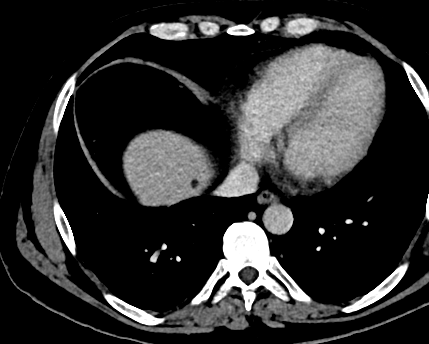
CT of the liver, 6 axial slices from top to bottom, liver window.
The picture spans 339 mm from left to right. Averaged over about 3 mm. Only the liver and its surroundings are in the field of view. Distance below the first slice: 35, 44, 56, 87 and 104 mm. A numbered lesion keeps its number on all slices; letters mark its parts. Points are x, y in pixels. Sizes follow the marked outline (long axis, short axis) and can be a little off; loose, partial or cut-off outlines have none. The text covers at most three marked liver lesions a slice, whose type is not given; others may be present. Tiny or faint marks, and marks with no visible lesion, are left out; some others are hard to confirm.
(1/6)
(1) This slice shows a hypoattenuating lesion in the liver, about 7 mm. It is too small to characterize. Location on the image: (194, 183).
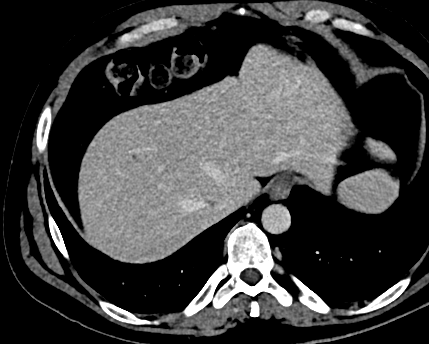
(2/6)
(2) There is a hypoattenuating lesion in the right hepatic lobe, measuring about 3 mm. It is too small to characterize. Location on the image: (134, 156).
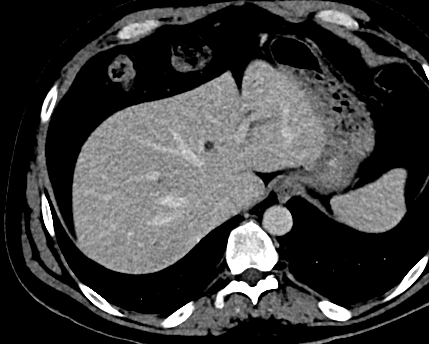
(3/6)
(3) This slice shows a hypoattenuating focal lesion in the liver, about 9 mm. It is too small to characterize. Position: (208, 145).
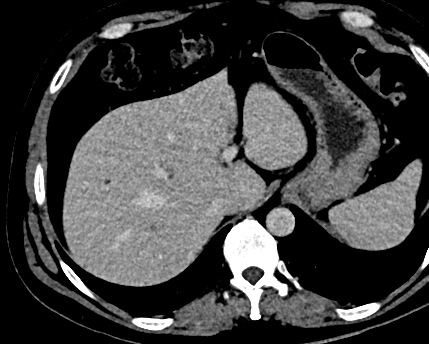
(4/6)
At least two marked liver lesions are seen on this slice. (4) Hypoattenuating focal lesion, 6 mm, in the right hepatic lobe, at (107, 181). (5) 4 mm hypoattenuating lesion in the right hepatic lobe, at (152, 227). At this size, both are too small to characterize.
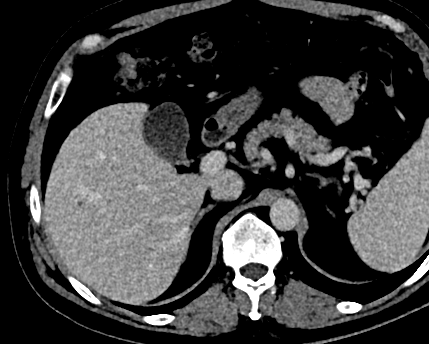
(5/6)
(6) There is a hypoattenuating focal lesion in the right hepatic lobe, measuring about 3 mm. At this size it is too small to characterize. Location on the image: (80, 203).
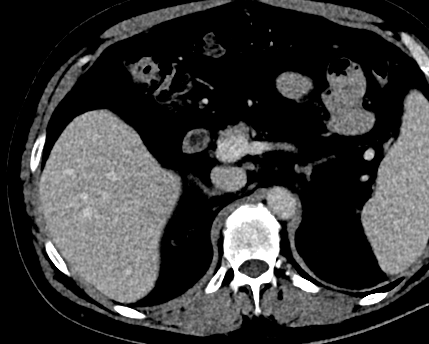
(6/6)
No focal liver lesion is marked on this slice. The liver measures about 95 HU.
Summary: Six marked liver lesions are seen on these slices.